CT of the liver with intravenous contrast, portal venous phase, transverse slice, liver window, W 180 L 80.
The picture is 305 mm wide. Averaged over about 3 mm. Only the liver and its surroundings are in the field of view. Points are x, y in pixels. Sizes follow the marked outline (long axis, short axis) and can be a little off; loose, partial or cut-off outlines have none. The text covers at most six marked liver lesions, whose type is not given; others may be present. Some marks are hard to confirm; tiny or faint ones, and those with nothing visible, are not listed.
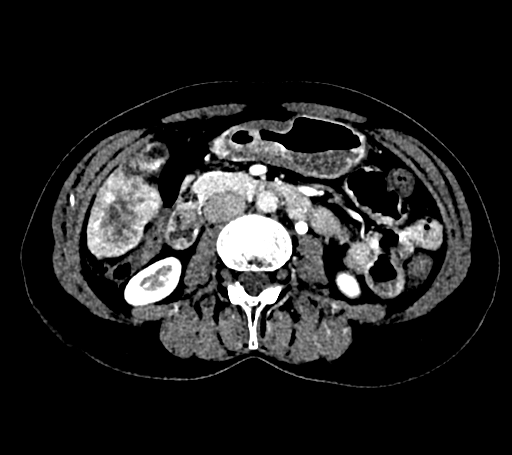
Findings: There is a lesion with heterogeneous contrast enhancement in the right liver lobe, measuring about 42 x 28 mm. Its values run from about 45 to 140 HU.
Summary: Lesion with heterogeneous contrast enhancement in the right liver lobe, 4.2 cm on this slice.